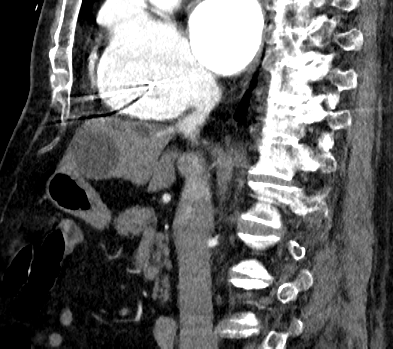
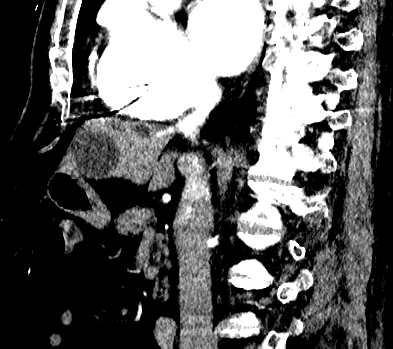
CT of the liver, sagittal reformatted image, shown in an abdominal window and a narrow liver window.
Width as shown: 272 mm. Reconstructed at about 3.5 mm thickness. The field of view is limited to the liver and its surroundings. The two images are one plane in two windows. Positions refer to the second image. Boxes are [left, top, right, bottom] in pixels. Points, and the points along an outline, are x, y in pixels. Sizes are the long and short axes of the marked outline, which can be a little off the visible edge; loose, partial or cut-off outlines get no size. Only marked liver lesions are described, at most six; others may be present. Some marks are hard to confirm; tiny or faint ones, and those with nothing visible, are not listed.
Two focal liver lesions are marked on this plane. (1) Hypoattenuating focal lesion, 37 x 32 mm, in the left hepatic lobe, within [70, 132, 117, 177]. (2) Hypoattenuating focal lesion, 10 x 8 mm, in the left lobe, within [137, 124, 148, 136]. Lesion 1 measures about 5 HU against about 45 HU in the liver around it.